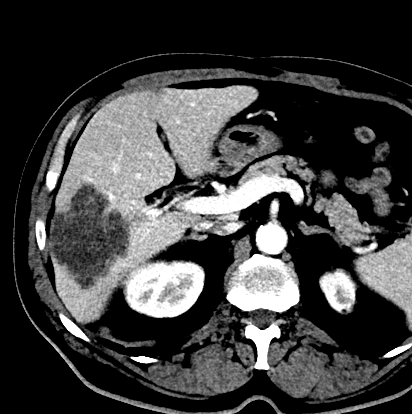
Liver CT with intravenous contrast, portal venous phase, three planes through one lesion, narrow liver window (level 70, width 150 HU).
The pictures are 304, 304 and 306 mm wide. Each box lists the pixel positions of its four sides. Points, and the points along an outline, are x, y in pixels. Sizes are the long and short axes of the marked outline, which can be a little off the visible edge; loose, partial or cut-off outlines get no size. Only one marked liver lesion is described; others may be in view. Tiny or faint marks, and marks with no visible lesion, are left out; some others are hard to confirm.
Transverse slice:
This slice shows an ovoid poorly enhancing, hypoattenuating lesion in the right lobe, about 78 x 59 mm. It is hypoattenuating to the liver parenchyma by about 65 HU (35 versus 100 HU). It lies within left=49, top=184, right=129, bottom=288.
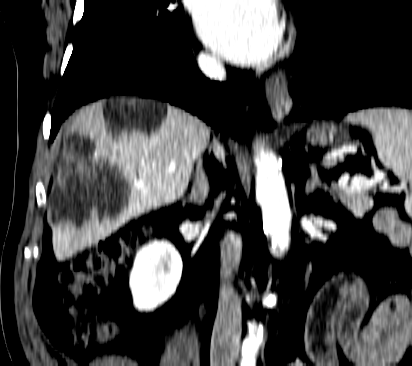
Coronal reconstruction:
76 x 65 mm. Location on the image: left=49, top=132, right=130, bottom=226.
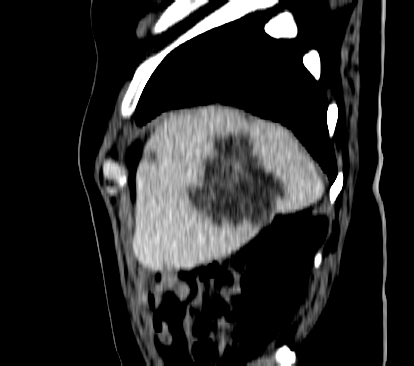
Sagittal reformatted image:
75 x 66 mm. Position: left=186, top=132, right=286, bottom=229.
Summary: The lesion is 6.1 x 7.8 x 8.0 cm in extent (transverse x anteroposterior x craniocaudal), about 130 mL.